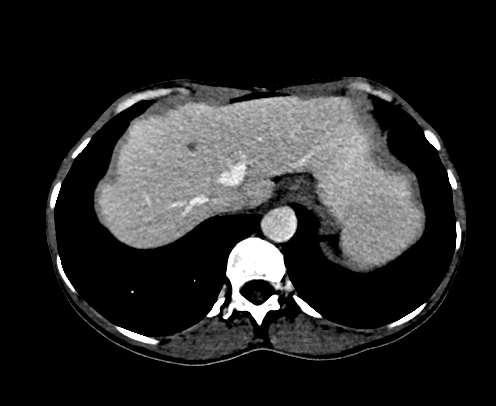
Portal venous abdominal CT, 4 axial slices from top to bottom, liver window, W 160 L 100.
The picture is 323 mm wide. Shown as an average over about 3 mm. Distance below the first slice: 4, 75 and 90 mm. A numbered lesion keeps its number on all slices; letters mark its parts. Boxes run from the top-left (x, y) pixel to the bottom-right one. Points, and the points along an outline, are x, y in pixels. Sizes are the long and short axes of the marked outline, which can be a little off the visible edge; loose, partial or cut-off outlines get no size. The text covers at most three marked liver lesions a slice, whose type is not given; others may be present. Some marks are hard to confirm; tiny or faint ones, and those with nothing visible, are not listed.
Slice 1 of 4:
(1) There is a hypoattenuating focal lesion in the liver, measuring about 7 mm. It is too small to characterize. It lies within (187, 142) to (196, 150).
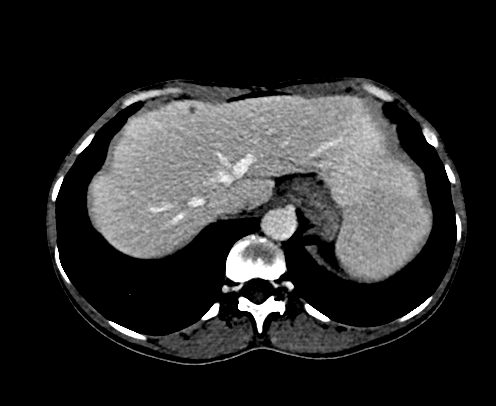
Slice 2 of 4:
(2) There is a hypoattenuating lesion in the liver, measuring about 5 mm. It is too small to characterize. Its bounding box is (188, 105) to (196, 112).
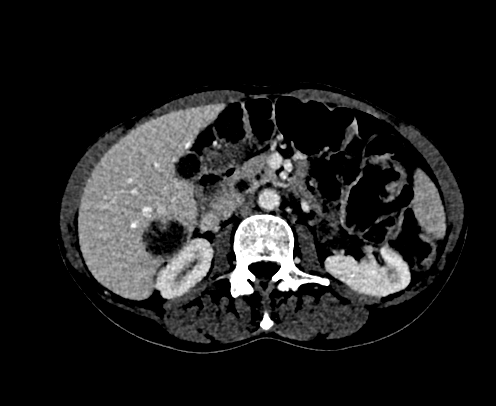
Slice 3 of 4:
(3) There is a hypoattenuating lesion in the right hepatic lobe, measuring about 30 x 25 mm. It is hypoattenuating to the liver parenchyma by about 90 HU (25 versus 115 HU). Location on the image: (143, 220) to (187, 257).
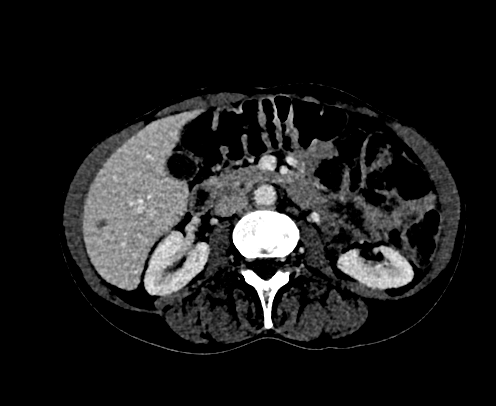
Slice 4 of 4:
(4) A hypoattenuating focal lesion is seen in the right hepatic lobe; it measures about 7 x 5 mm on this slice. At this size it is too small to characterize. Position: (97, 220) to (106, 227).
Impression: The scan holds four marked liver lesions. The largest spans 30 mm transverse, 25 mm anteroposterior and 24 mm craniocaudal, volume about 8.5 mL.